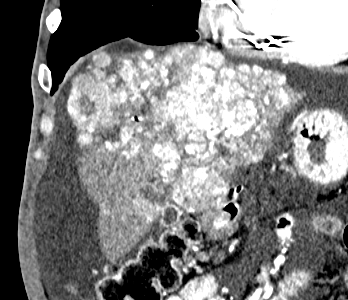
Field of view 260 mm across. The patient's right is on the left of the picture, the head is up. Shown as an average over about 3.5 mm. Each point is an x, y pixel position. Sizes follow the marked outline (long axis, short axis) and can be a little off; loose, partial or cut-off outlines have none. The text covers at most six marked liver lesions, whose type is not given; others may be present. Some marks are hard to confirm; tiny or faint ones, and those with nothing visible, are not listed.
CT abdomen, coronal reconstruction, narrow liver window (level 40, width 150 HU).
Description: A large hyperattenuating lesion is seen in the liver. Its attenuation is about 80 HU; the adjacent liver is about 35 HU. Its attenuation is heterogeneous. It lies at (183, 122).
Impression: Large hyperattenuating lesion in the liver.